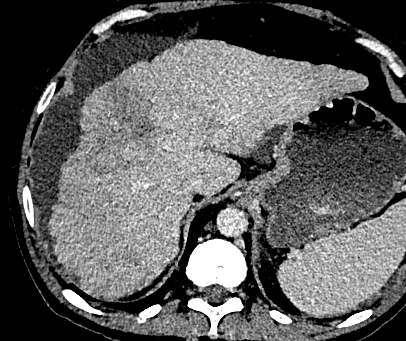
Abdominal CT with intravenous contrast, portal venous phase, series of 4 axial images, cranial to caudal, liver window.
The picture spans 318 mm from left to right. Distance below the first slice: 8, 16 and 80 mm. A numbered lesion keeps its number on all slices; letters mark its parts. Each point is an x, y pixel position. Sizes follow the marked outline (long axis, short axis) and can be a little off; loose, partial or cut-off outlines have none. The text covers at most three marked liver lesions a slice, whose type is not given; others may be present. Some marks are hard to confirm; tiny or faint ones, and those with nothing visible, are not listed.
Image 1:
(1) A large faintly hypoattenuating lesion is seen in the liver. It measures about 55 HU against about 70 HU in the liver around it. It lies at (122, 115).
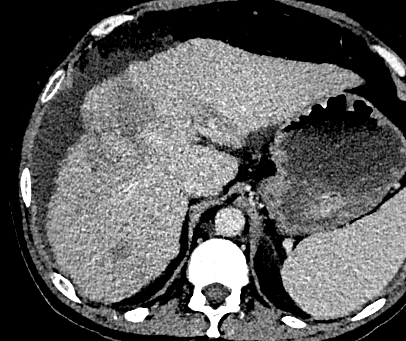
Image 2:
This slice shows at least two marked liver lesions. (1) Large faintly hypoattenuating lesion, in the liver, at (120, 112). (2) Oval hypoattenuating lesion, 2.0 x 1.5 cm, in the right liver lobe, toward the back, at (122, 250). Lesion 1's attenuation is about 55 HU; the adjacent liver is about 70 HU.
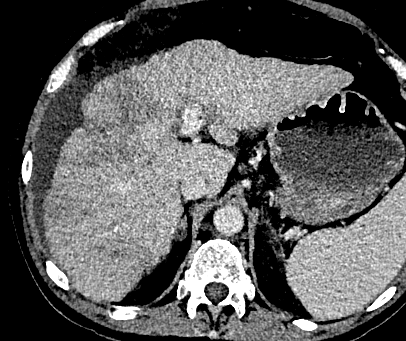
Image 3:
At least two marked liver lesions are seen on this slice. (1) Large faintly hypoattenuating mass, in the liver, at (122, 107). (3) Hypoattenuating lesion, in the left hepatic lobe, at (213, 116). Lesion 1 measures about 55 HU against about 70 HU in the liver around it. It could be a cluster of lesions or two adjacent lesions that have merged.
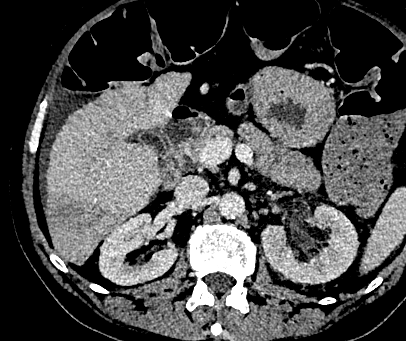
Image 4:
(4) This slice shows a mildly hypoattenuating lesion in the right hepatic lobe. It is hypoattenuating to the liver parenchyma by about 10 HU (55 versus 65 HU). It lies at (72, 214).
Summary: These slices show four marked liver lesions in both lobes.